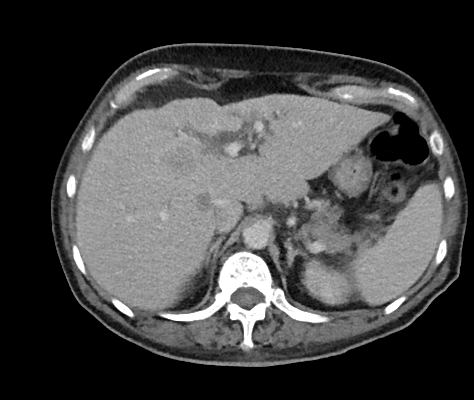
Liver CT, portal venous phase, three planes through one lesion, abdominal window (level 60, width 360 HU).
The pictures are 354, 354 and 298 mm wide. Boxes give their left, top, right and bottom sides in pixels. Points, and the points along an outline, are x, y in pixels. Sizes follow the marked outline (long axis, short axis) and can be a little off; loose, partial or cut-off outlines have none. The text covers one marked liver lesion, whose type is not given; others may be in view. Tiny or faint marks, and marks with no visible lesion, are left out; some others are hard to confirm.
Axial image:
This slice shows a round hypoattenuating focal lesion in the liver, about 14 by 12 mm. It measures about 65 HU against about 100 HU in the liver around it. Location on the image: left=196, top=193, right=210, bottom=210.
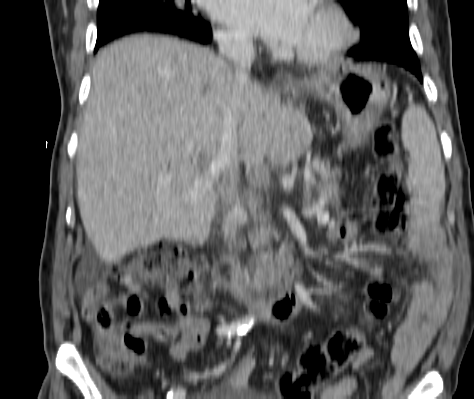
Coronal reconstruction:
17 by 10 mm. Its bounding box is left=196, top=151, right=211, bottom=173.
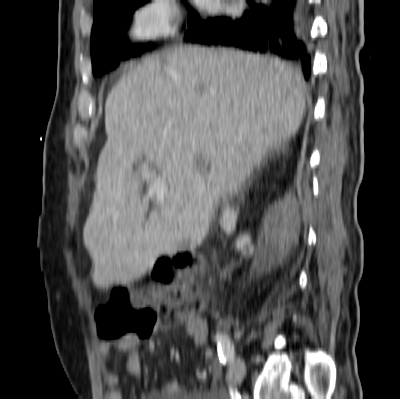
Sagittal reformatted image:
18 by 13 mm. Location on the image: left=194, top=151, right=210, bottom=173.
Impression: The lesion spans 12 mm transverse, 13 mm anteroposterior and 18 mm craniocaudal, volume about 1.4 mL.